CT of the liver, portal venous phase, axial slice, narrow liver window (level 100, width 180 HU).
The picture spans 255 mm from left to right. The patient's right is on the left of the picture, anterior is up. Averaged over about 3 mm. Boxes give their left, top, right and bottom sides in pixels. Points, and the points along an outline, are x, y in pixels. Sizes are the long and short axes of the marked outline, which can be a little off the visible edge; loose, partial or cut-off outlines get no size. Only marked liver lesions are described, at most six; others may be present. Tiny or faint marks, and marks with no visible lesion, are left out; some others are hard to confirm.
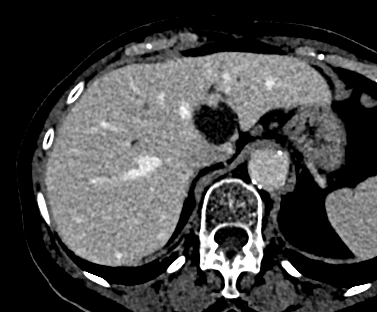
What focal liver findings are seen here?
A rounded hypoattenuating focal lesion is seen in the liver; it measures about 30 by 26 mm on this slice.
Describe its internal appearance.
It measures about 15 HU against about 110 HU in the liver around it. Its margin is well defined.
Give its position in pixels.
Outline: (217, 106) (225, 106) (229, 108) (236, 117) (236, 126) (232, 135) (221, 143) (214, 143) (208, 140) (196, 127) (193, 117) (194, 112) (202, 107).